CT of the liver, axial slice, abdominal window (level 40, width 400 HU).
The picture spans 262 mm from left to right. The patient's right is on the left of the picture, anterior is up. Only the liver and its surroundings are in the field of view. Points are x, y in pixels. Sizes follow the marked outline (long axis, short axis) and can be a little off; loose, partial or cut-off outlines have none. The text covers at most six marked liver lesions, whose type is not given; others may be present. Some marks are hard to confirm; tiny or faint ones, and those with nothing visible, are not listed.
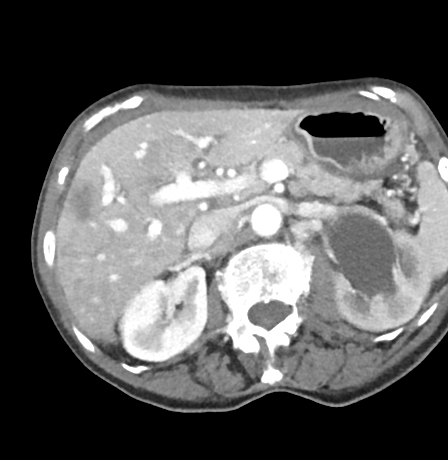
FINDINGS: Hypoattenuating lesion in the right lobe. Its attenuation is about 80 HU; the adjacent liver is about 135 HU. Position: (84, 201).
Impression: Hypoattenuating lesion in the right lobe on this slice.